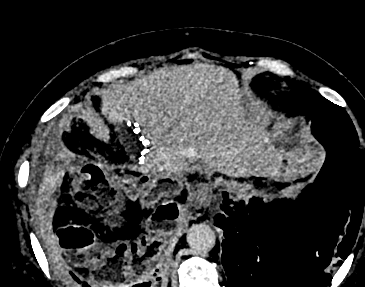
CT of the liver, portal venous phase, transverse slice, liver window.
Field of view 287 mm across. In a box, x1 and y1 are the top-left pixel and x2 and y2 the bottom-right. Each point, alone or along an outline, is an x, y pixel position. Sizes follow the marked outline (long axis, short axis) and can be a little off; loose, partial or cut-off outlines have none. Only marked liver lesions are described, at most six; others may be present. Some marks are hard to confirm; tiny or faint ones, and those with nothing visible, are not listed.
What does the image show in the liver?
There is a hypoattenuating lesion in the liver. This slice passes near its upper end.
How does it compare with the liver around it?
Its attenuation is about 45 HU; the adjacent liver is about 75 HU.
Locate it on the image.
It lies at (289, 141).